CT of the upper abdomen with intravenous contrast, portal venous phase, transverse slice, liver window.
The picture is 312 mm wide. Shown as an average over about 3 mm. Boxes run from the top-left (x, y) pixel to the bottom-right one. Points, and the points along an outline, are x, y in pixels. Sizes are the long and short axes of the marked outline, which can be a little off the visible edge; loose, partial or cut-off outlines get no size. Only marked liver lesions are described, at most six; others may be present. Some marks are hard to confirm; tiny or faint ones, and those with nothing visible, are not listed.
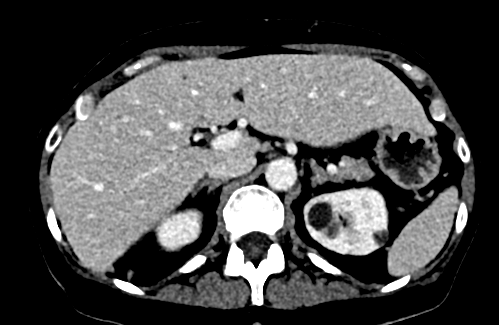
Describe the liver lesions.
There is a hypoattenuating focal lesion in the liver, measuring about 0.4 cm. It is too small to characterize.
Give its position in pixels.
Outline: 182,75 186,75 186,79 182,79.